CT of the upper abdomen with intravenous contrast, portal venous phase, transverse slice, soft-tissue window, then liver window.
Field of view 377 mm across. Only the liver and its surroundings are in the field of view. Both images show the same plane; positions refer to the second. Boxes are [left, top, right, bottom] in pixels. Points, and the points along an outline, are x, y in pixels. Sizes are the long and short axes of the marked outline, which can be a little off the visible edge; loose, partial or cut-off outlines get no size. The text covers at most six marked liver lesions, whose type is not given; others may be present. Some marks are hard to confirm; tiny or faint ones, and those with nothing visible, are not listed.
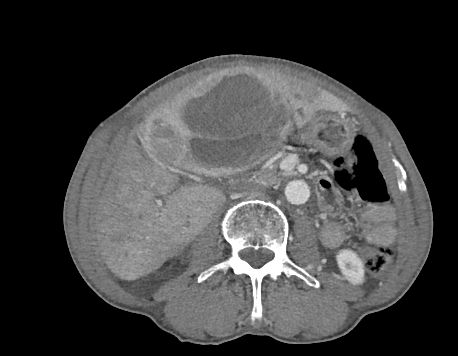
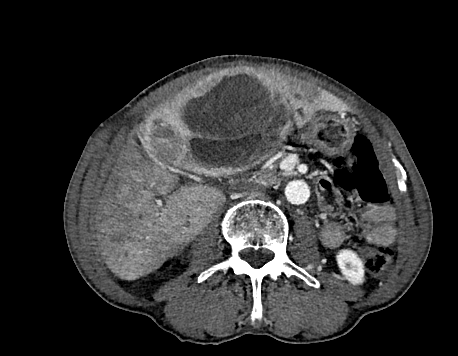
Findings: This slice shows at least two marked areas that join into one lesion outside it. (1a) 8.8 x 7.7 cm round hypoattenuating, poorly enhancing part mainly in the left lobe, within [183, 74, 288, 167]. (1b) Faintly hypoattenuating part, 3.8 x 2.6 cm, mostly in the right hepatic lobe, within [150, 119, 181, 162]. Part 1a's attenuation is about 35 HU; the adjacent liver is about 85 HU.